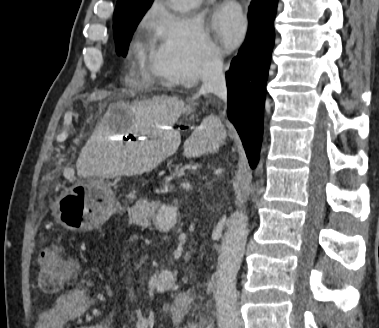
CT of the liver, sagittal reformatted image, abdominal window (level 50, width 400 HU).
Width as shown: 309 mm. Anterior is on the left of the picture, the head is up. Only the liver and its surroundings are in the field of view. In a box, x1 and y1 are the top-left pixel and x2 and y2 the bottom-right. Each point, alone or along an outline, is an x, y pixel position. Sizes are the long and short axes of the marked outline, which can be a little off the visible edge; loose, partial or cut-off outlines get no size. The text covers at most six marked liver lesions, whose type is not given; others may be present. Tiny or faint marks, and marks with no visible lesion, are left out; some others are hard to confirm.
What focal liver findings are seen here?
There is a hypoattenuating lesion in the liver, measuring about 25 x 22 mm.
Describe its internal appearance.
It measures about 35 HU against about 90 HU in the liver around it.
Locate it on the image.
Outline: 119,105 125,105 130,109 133,115 132,124 125,133 112,133 107,128 105,119 109,111 115,107 118,107.